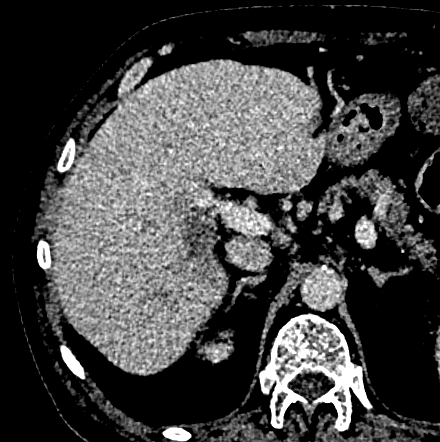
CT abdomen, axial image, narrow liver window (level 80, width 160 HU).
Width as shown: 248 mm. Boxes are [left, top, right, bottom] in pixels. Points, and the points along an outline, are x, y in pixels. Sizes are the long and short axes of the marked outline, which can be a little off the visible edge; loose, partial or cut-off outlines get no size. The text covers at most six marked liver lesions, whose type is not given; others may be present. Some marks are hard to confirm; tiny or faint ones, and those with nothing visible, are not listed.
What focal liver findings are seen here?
Two focal liver lesions are marked on this slice. (1) Hypoattenuating lesion mainly in the right lobe, subcapsular, at (198, 233). This slice passes near its lower end. (2) Hypoattenuating lesion in the right hepatic lobe, posteriorly, at (161, 295). This slice passes near its upper end.
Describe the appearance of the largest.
Lesion 1's attenuation is about 65 HU; the adjacent liver is about 95 HU. Its attenuation is heterogeneous, from about 35 to 95 HU.